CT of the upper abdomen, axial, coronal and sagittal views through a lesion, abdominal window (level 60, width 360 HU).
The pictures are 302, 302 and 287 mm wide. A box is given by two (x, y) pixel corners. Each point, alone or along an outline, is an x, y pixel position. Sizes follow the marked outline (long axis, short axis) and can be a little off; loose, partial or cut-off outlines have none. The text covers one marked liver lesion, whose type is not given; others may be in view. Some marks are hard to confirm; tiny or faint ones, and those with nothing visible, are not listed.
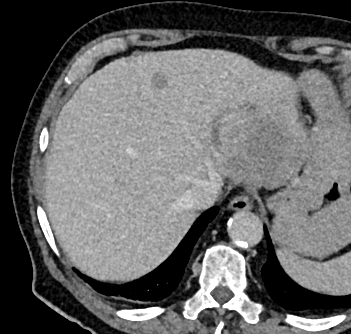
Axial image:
Round hypoattenuating lesion in the left lobe, about 15 by 14 mm. It measures about 70 HU against about 110 HU in the liver around it. Its bounding box is (151, 72)-(167, 88).
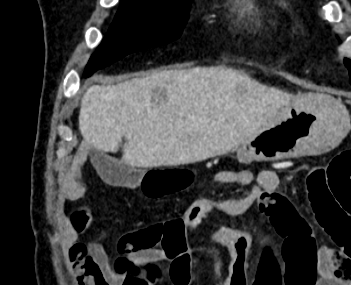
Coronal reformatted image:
18 by 16 mm. It lies within (151, 86)-(167, 105).
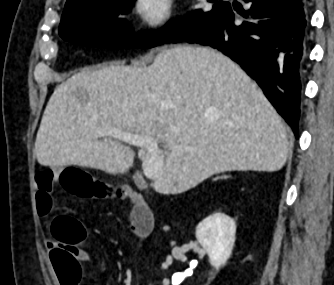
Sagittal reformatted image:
18 by 14 mm. Position: (71, 86)-(89, 105).
Conclusion: The lesion is 1.5 x 1.6 x 1.7 cm in extent (transverse x anteroposterior x craniocaudal), about 2 mL.